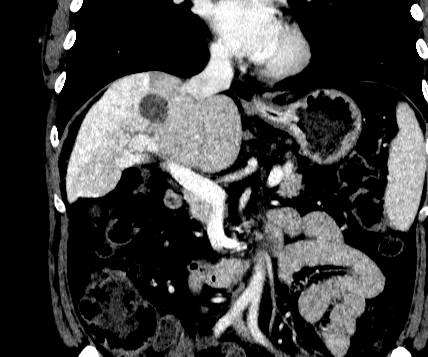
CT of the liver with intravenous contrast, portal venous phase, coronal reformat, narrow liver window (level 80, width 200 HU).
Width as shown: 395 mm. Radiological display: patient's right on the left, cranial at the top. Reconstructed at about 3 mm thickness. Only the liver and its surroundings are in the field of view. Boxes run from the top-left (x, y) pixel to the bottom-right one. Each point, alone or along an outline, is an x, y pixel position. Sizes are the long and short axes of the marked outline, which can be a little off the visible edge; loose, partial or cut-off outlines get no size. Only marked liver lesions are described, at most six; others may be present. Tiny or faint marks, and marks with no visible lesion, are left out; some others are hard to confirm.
Description: A rounded hypoattenuating, poorly enhancing mass is seen in the right liver lobe; it measures about 3.1 x 2.6 cm on this plane. It measures about 45 HU against about 125 HU in the liver around it. It is well circumscribed. Its edge follows 148,93 158,94 165,99 167,102 166,117 163,122 161,123 151,122 150,120 144,117 140,112 139,107 140,101.
IMPRESSION: Rounded hypoattenuating, poorly enhancing mass in the right liver lobe, up to 3.1 cm here.